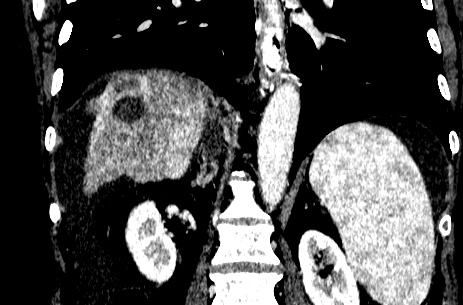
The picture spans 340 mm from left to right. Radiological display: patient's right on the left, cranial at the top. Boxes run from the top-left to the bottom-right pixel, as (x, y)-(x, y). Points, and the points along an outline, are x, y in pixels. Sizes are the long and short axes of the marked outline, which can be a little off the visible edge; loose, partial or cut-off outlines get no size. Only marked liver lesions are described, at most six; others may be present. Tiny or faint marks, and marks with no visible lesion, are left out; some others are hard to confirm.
Portal venous CT of the liver, coronal reformat, liver window, W 150 L 90.
One marked liver lesion appears as at least two separate parts on this plane. (1a) Large part, in the right lobe, at (131, 114). (1b) Hypoattenuating part, in the right hepatic lobe, at (146, 72).